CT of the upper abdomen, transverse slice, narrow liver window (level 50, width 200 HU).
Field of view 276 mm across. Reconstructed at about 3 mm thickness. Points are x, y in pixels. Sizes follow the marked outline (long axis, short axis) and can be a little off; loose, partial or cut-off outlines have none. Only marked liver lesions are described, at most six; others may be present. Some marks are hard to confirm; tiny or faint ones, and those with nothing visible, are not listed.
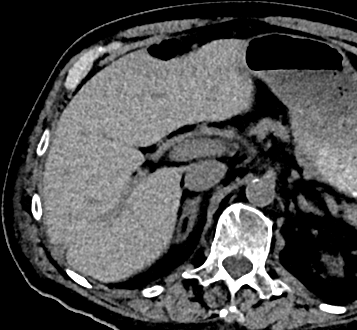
Description: This slice shows a hypoattenuating lesion in the right lobe, toward the back. Location on the image: (61, 248).
Conclusion: Hypoattenuating lesion in the right lobe.